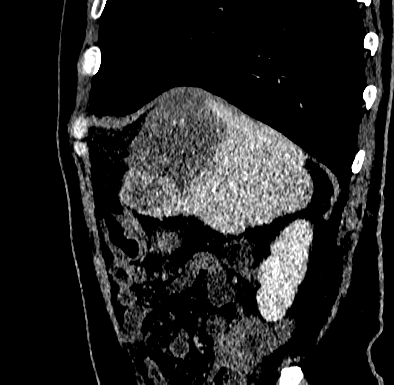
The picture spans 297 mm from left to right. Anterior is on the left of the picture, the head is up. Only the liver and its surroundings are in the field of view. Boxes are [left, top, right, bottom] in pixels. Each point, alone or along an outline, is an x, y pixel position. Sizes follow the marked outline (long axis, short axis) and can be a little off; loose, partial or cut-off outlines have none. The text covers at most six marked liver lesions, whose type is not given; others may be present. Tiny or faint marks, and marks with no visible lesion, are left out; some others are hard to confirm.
Abdominal CT, sagittal reformatted image, liver window.
- Findings: This plane shows a large hypoattenuating mass in the right liver lobe.
- Appearance: Its attenuation is about 35 HU; the adjacent liver is about 75 HU.
- Position: (176, 146).
- Impression: Large hypoattenuating mass in the right liver lobe.